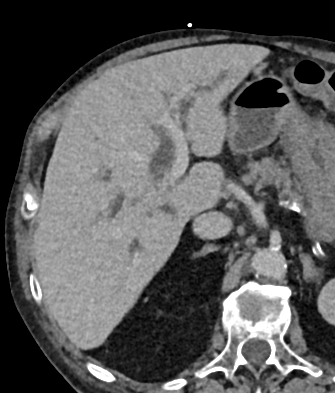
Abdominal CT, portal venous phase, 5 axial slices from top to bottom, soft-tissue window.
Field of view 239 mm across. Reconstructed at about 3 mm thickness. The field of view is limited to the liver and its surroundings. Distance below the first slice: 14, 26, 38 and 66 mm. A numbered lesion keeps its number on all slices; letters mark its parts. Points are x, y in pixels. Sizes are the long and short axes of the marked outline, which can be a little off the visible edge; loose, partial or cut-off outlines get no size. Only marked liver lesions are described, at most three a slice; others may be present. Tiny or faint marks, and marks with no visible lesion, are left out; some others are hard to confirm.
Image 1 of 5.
No marked lesion here. Liver attenuation is about 100 HU.
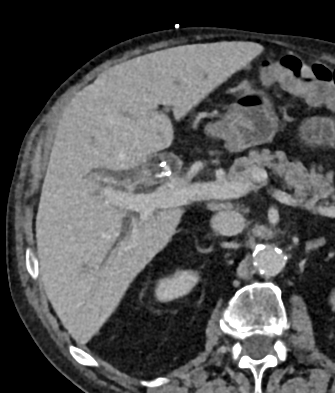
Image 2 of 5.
(1) There is a hypoattenuating focal lesion in the right hepatic lobe, posteriorly. This slice passes near its upper end. It lies at (84, 267).
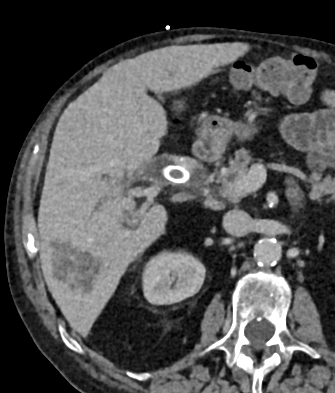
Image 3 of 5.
(1) An oval poorly enhancing, hypoattenuating mass lesion is seen in the right hepatic lobe, posteriorly; it measures about 45 x 31 mm on this slice. It measures about 55 HU against about 105 HU in the liver around it.
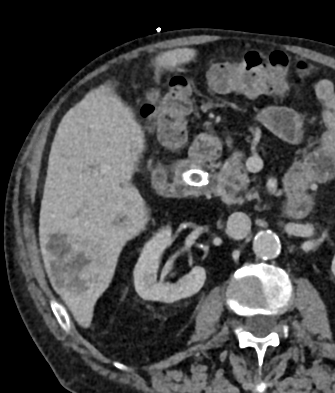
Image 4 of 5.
(1) There is a hypoattenuating mass lesion in the right hepatic lobe. It is hypoattenuating to the liver parenchyma by about 45 HU (60 versus 105 HU). It is partially enhancing, ranging from about 25 to 100 HU. Position: (73, 263).
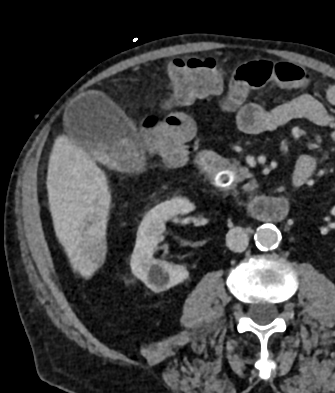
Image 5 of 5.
(1) Hypoattenuating lesion in the right hepatic lobe, subcapsular. This slice passes near its lower end. It measures about 75 HU against about 100 HU in the liver around it. Location on the image: (91, 252).
Conclusion: One liver lesion is marked in the scan in the right lobe.